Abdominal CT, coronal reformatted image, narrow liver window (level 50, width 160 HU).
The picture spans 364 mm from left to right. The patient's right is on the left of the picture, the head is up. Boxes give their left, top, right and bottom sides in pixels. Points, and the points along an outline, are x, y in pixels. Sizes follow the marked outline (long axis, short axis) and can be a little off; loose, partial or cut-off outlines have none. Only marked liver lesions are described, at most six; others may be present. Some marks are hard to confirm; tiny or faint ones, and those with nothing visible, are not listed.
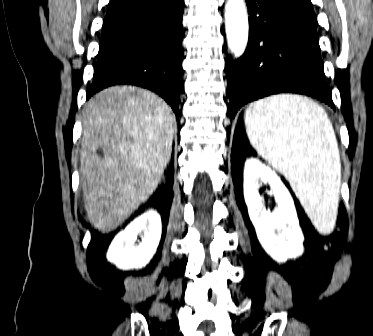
Oval hypoattenuating focal lesion in the right liver lobe, about 11 x 8 mm. It measures about 15 HU against about 70 HU in the liver around it. Its edge follows (98, 147) (102, 147) (104, 152) (102, 157) (98, 157) (97, 155).